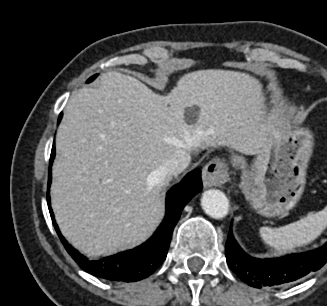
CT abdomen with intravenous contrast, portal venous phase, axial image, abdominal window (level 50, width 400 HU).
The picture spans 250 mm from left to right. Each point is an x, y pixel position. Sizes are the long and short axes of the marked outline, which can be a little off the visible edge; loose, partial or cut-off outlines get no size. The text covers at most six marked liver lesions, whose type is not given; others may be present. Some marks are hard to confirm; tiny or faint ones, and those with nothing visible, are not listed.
{"findings": "A hypoattenuating lesion is seen in the left lobe; it measures about 16 by 12 mm on this slice.", "appearance": "It measures about 10 HU against about 110 HU in the liver around it. It is well circumscribed.", "impression": "Hypoattenuating lesion in the left lobe, 1.6 cm on this slice."}